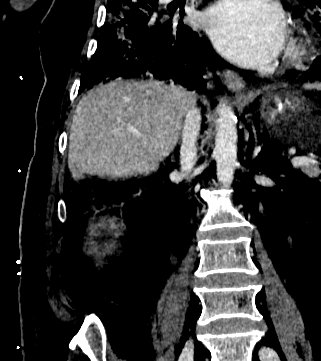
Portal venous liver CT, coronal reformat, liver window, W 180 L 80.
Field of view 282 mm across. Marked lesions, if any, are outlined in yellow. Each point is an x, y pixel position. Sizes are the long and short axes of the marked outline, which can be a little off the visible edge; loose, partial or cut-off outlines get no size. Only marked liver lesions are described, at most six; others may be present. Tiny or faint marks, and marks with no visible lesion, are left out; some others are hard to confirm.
No marked lesion here.